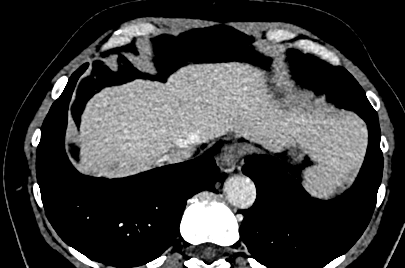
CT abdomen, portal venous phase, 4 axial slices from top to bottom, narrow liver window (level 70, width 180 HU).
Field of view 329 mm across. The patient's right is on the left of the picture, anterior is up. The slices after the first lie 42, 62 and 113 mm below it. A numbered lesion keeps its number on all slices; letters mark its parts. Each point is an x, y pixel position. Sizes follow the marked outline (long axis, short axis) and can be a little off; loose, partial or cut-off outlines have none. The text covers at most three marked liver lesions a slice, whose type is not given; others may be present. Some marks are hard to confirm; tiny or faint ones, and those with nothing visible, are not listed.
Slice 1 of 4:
(1) Ovoid hypoattenuating focal lesion in the right liver lobe, about 10 x 7 mm. It measures about 70 HU against about 95 HU in the liver around it. Position: (113, 167).
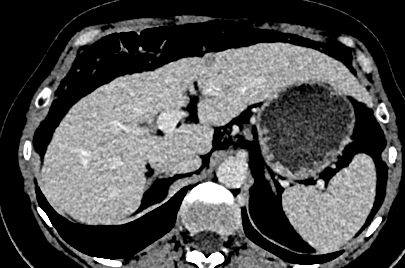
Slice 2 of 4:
(2) There is a rounded hypoattenuating lesion in the left liver lobe, abutting the liver capsule, measuring about 11 x 9 mm. It measures about 75 HU against about 100 HU in the liver around it. It lies at (210, 59).
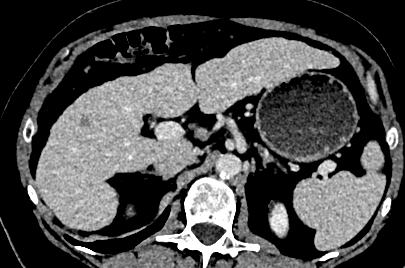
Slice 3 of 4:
(3) This slice shows a round hypoattenuating lesion in the right liver lobe, about 10 x 9 mm. It is hypoattenuating to the liver parenchyma by about 35 HU (65 versus 100 HU). Location on the image: (84, 121).
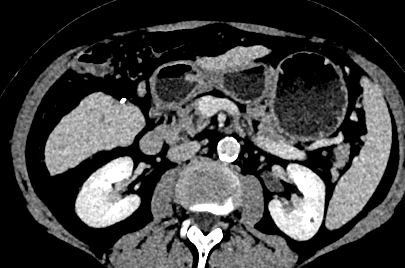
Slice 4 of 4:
(4) Hypoattenuating lesion in the right liver lobe, about 6 x 4 mm. At this size it is too small to characterize. It lies at (102, 118).
IMPRESSION: Four marked liver lesions are seen on these slices in both lobes.